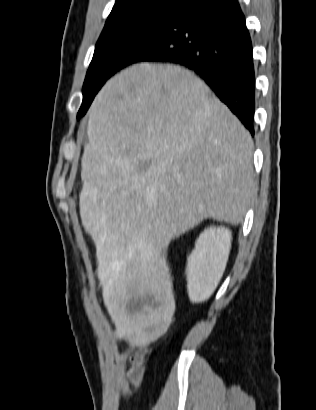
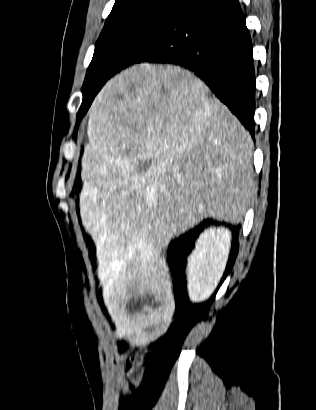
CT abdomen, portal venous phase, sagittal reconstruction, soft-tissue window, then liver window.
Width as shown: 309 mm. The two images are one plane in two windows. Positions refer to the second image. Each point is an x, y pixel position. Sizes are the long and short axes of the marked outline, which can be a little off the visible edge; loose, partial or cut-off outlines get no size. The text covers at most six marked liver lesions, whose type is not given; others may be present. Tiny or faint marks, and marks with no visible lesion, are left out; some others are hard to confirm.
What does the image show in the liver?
At least two marked liver lesions are seen on this plane. (1) Large almost isoattenuating lesion in the right hepatic lobe, at (143, 118). (2) Hypoattenuating mass, in the right liver lobe, at (142, 301).